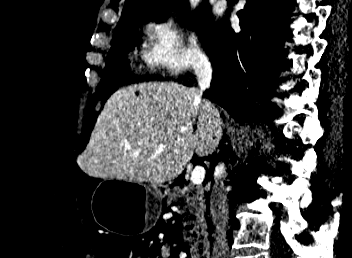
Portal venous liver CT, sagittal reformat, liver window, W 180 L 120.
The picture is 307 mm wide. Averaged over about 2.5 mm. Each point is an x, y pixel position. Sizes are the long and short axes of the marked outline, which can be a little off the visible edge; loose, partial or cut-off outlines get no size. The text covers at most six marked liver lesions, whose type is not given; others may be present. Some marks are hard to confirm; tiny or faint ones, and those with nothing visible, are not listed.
This plane shows a hypoattenuating focal lesion in the liver, about 0.5 cm. It lies at (137, 93).